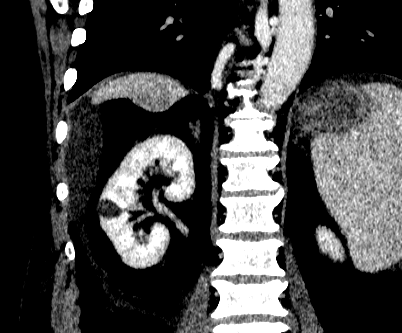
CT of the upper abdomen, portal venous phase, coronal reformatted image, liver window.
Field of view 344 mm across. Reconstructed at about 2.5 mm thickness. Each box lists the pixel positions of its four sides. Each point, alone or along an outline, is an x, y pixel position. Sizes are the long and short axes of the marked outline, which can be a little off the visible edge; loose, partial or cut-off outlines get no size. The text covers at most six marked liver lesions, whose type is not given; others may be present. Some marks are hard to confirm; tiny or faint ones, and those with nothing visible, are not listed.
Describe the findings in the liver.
Hypoattenuating focal lesion in the liver, about 29 by 23 mm.
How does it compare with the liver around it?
It measures about 75 HU against about 95 HU in the liver around it.
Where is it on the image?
Its bounding box is left=137, top=85, right=170, bottom=111.